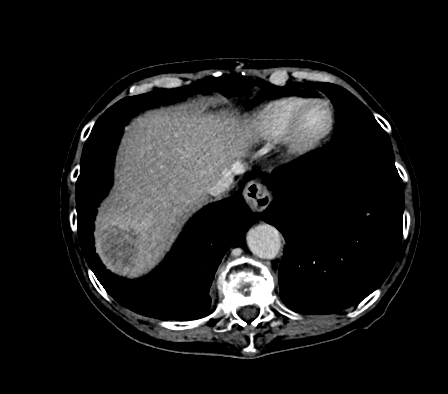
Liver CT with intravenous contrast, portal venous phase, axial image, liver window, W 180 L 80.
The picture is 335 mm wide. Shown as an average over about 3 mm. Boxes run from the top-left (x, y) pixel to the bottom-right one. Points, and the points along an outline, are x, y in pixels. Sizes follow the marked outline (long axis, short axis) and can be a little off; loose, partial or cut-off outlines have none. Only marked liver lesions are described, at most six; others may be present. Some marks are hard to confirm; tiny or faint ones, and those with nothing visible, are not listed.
This slice shows a mildly hypoattenuating mass lesion in the right lobe, toward the back. It is larger on the slices below. Its attenuation is about 70 HU; the adjacent liver is about 85 HU. Location on the image: (120, 248).